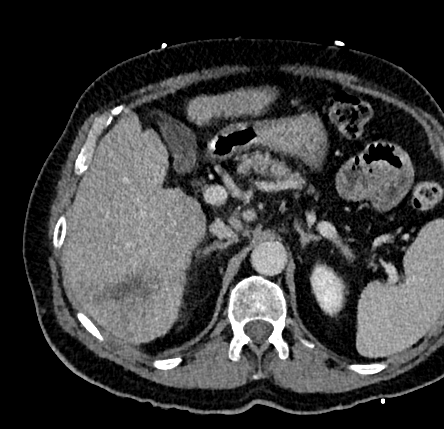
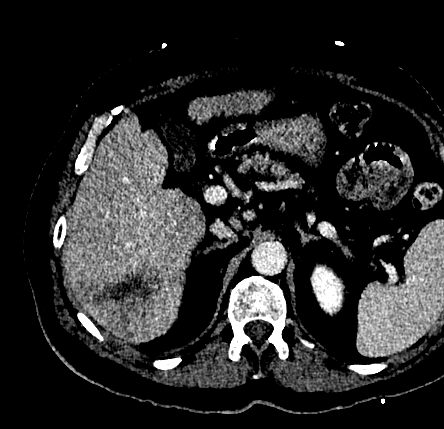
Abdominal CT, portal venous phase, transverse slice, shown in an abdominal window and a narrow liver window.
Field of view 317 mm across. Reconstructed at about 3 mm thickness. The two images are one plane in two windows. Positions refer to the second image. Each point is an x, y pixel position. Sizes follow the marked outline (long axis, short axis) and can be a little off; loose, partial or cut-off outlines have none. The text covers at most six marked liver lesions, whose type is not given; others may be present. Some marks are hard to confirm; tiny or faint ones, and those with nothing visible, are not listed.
Findings: Lobulated hypoattenuating lesion in the right liver lobe, posteriorly. Its attenuation is about 45 HU; the adjacent liver is about 80 HU. It is partially enhancing, ranging from about 10 to 80 HU. It could be a cluster of lesions or two adjacent lesions that have merged. Position: (122, 298).
Conclusion: Lobulated hypoattenuating lesion in the right liver lobe.